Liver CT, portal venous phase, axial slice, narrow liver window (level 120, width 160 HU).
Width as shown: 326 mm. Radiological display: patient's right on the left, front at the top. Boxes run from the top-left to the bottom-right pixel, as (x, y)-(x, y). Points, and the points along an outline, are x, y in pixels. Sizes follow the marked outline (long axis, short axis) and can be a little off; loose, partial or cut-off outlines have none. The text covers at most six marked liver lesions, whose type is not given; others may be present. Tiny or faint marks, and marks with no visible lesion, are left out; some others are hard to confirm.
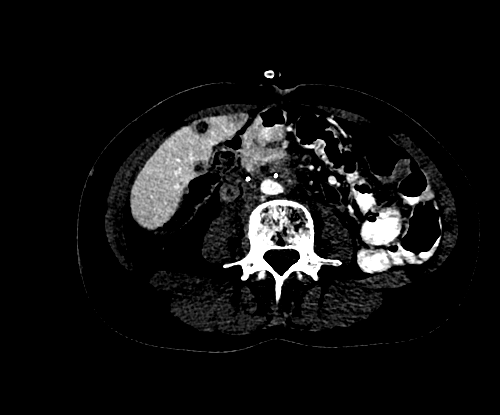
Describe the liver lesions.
This slice shows two marked liver lesions. (1) 9 mm hypoattenuating lesion in the liver, within (196, 122)-(207, 133). (2) Hypoattenuating lesion, 7 mm, in the right liver lobe, subcapsular, within (194, 163)-(204, 172). At this size, lesion 2 is too small to characterize.